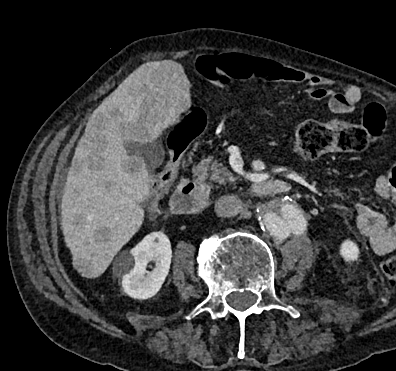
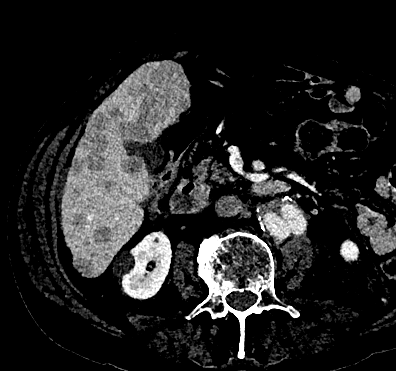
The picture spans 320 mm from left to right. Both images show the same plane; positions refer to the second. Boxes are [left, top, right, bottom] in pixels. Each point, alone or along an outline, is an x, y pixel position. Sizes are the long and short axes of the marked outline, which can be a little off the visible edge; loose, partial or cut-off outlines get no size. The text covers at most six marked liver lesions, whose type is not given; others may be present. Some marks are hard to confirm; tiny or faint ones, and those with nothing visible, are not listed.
CT abdomen, portal venous phase, transverse slice, shown in an abdominal window and a narrow liver window.
FINDINGS: This slice shows four marked areas that join into one lesion outside it. (1a) Large hypoattenuating part, in the liver, at (152, 90). It is larger on the slices above. (1b) Part, in the right hepatic lobe, abutting the liver capsule, at (87, 261). This slice passes near its lower end. (1c) Hypoattenuating part, in the right lobe, at (133, 165). It is larger on the slices above. (1d) Hypoattenuating part in the right lobe, at (110, 184). It is larger on the slices above. Part 1a's attenuation is about 80 HU; the adjacent liver is about 100 HU. It could be a cluster of lesions or two adjacent lesions that have merged.